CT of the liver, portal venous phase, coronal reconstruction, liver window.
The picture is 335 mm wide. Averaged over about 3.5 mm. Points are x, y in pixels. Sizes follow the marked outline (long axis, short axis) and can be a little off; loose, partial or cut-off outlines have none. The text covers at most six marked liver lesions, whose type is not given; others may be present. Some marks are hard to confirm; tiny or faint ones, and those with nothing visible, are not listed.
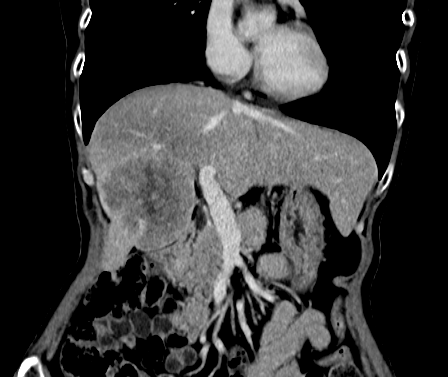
FINDINGS: There is a slightly hypoattenuating lesion mainly in the right lobe, measuring about 7.2 x 6.4 cm. Its attenuation is about 65 HU; the adjacent liver is about 80 HU.
Summary: Slightly hypoattenuating lesion, 7.2 cm, mainly in the right lobe.